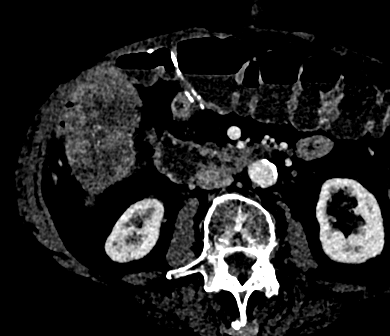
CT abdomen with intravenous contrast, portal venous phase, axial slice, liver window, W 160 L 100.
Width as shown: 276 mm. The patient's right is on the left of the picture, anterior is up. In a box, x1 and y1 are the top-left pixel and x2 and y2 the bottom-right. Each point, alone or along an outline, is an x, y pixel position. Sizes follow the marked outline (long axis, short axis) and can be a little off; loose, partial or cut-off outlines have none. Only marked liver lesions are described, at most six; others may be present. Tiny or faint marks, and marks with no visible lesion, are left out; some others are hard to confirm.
- Findings: A lesion is seen mostly in the right hepatic lobe, subcapsular; it measures about 8.0 x 5.0 cm on this slice.
- Appearance: It enhances unevenly, from about 40 to 85 HU.
- Position: Its bounding box is x1=65 y1=80 x2=138 y2=191.
- Impression: Lesion, 8.0 cm, mostly in the right hepatic lobe.